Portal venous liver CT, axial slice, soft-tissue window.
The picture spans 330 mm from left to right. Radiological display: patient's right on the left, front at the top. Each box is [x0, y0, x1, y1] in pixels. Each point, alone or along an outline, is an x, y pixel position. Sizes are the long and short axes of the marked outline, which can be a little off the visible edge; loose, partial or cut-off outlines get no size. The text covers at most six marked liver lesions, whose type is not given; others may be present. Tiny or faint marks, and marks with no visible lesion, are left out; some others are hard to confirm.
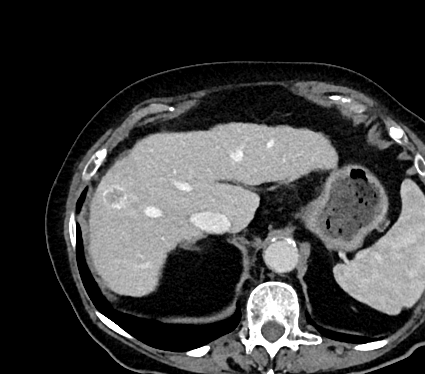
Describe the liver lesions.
This slice shows a hypoattenuating lesion in the right hepatic lobe.
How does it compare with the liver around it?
Its attenuation is about 100 HU; the adjacent liver is about 130 HU.
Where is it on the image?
It lies at (115, 196).